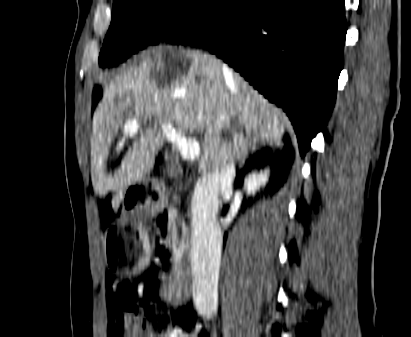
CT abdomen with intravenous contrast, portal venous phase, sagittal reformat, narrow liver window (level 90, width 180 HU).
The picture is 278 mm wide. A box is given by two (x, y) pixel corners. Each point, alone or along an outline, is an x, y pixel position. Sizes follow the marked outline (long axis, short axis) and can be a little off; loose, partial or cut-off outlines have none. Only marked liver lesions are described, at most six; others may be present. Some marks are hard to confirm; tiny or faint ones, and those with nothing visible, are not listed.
On this image: Round hypoattenuating, poorly enhancing lesion in the liver, about 30 x 25 mm. It measures about 60 HU against about 110 HU in the liver around it. Outline: (158, 49) (178, 49) (179, 53) (186, 53) (186, 57) (190, 58) (187, 74) (184, 74) (183, 79) (179, 79) (178, 83) (172, 83) (171, 88) (157, 88) (154, 80) (150, 79) (149, 71).
Impression: Round hypoattenuating, poorly enhancing lesion, 3.0 cm, in the liver.